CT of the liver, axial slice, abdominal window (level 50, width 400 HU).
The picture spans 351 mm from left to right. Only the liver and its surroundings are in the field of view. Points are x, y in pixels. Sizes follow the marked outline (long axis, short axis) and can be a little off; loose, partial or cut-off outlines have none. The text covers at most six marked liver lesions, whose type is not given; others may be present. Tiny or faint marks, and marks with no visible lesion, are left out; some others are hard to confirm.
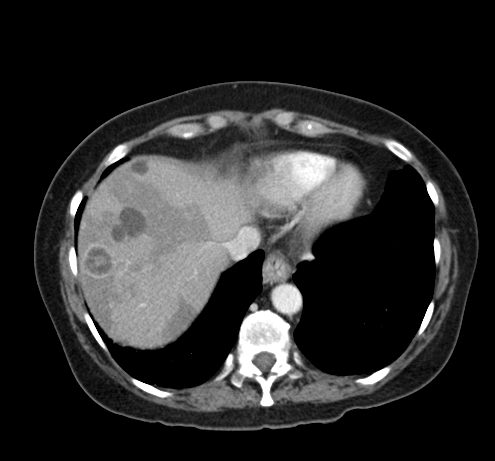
This slice shows at least four marked areas, which belong to at least two liver lesions. (1a) Hypoattenuating part, in the right liver lobe, at (131, 223). This slice passes near its upper end. (1b) Rounded hypoattenuating part in the right lobe, at (98, 261). It is larger on the slices below. (2) Hypoattenuating lesion, 12 by 11 mm, in the right lobe, toward the front, at (140, 167). (1c) Hypoattenuating part, in the right hepatic lobe, at (136, 266). This slice passes near its upper end. Part 1a is hypoattenuating to the liver parenchyma by about 65 HU (15 versus 80 HU). Its margin is well defined.